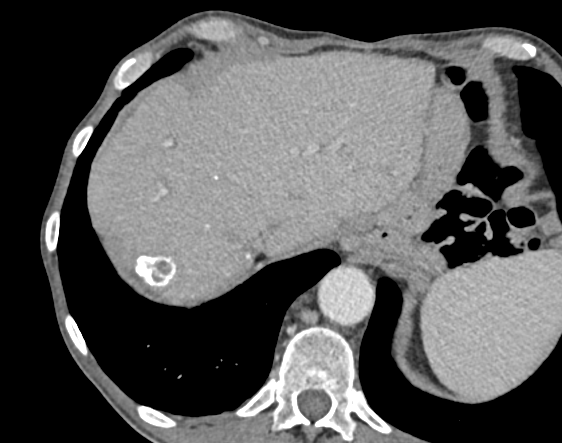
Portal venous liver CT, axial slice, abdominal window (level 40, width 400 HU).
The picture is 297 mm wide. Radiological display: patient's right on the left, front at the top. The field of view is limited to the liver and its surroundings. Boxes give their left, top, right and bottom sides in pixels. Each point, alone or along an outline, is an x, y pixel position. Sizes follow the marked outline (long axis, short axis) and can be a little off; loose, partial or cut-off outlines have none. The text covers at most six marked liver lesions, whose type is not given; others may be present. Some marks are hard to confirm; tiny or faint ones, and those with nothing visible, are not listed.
Hyperattenuating focal lesion in the right hepatic lobe, about 2.1 x 1.7 cm. It is hyperattenuating to the liver parenchyma by about 90 HU (175 versus 85 HU). It contains markedly hyperattenuating material (over 500 HU) at (141, 268). Its edge follows (144, 254) (163, 258) (170, 263) (172, 273) (166, 283) (150, 286) (137, 279) (134, 274) (134, 263) (137, 257).